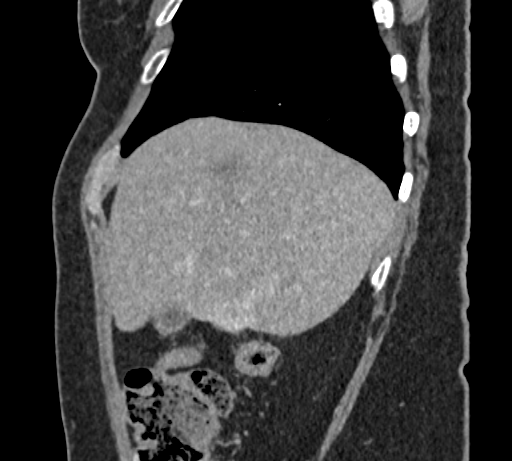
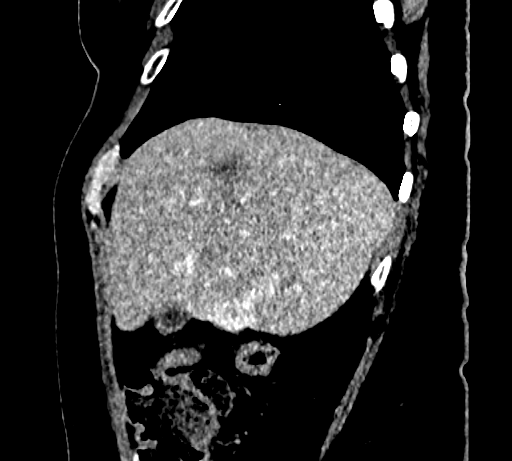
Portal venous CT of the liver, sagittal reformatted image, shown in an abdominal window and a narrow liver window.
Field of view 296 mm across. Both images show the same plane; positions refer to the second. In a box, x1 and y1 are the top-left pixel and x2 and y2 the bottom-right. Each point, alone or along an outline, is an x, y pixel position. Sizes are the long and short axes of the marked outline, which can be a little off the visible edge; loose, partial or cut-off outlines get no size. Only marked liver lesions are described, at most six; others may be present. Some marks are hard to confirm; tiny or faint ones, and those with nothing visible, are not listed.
FINDINGS: A hypoattenuating focal lesion is seen in the right liver lobe. It is hypoattenuating to the liver parenchyma by about 25 HU (50 versus 75 HU). Position: (225, 167).
IMPRESSION: Hypoattenuating focal lesion in the right liver lobe.